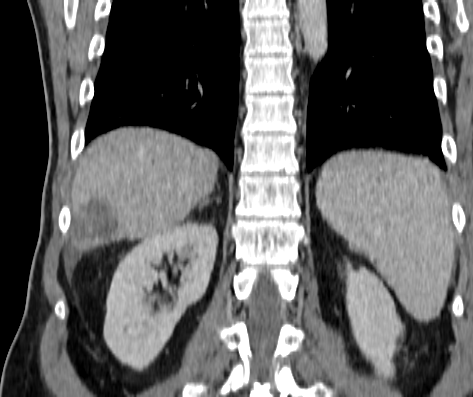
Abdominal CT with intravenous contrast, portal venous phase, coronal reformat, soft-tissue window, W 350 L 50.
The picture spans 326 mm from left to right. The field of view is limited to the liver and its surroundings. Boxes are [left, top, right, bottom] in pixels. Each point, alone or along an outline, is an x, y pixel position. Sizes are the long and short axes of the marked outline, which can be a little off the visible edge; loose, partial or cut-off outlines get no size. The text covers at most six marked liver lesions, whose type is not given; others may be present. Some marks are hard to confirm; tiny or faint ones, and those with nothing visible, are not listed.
Description: This plane shows a hypoattenuating, poorly enhancing mass in the right lobe, about 3.6 x 3.2 cm. It is hypoattenuating to the liver parenchyma by about 50 HU (35 versus 85 HU). Its outline runs through 86,200 105,200 106,203 109,203 110,208 113,209 118,220 118,228 114,237 110,237 109,240 98,240 97,243 88,243 87,246 85,243 76,243 72,237 74,215 78,206 80,206 81,203 85,203.
Conclusion: Hypoattenuating, poorly enhancing mass, 3.6 cm, in the right lobe.